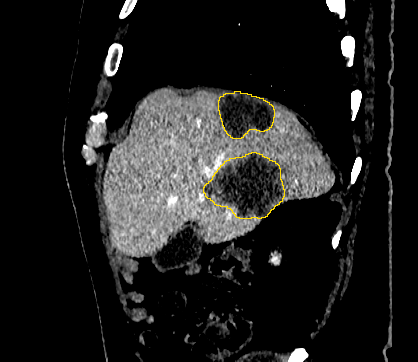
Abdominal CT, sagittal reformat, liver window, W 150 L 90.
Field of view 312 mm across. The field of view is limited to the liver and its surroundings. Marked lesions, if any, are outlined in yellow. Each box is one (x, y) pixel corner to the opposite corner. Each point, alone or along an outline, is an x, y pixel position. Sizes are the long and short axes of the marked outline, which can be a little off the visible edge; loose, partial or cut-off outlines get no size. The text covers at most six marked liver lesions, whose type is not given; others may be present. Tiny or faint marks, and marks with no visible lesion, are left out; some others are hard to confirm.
Two focal liver lesions are marked on this plane. (1) 60 x 49 mm hypoattenuating lesion in the right hepatic lobe, at (251, 186). (2) Hypoattenuating lesion, 43 x 34 mm, in the right lobe, abutting the liver capsule, at (240, 112). Lesion 1's attenuation is about 40 HU; the adjacent liver is about 100 HU. It is heterogeneous, ranging from about 15 to 75 HU.